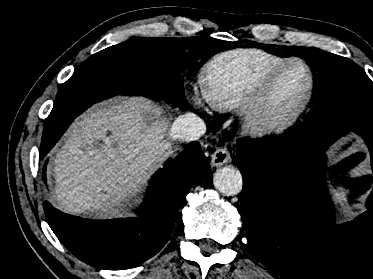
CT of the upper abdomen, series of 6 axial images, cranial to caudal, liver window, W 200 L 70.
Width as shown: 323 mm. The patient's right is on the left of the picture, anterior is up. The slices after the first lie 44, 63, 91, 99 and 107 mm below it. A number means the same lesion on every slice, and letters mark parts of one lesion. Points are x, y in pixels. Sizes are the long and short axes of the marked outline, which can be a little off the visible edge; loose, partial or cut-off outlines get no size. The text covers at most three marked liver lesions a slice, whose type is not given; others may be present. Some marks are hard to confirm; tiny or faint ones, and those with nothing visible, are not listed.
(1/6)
This slice shows at least three marked liver lesions. (1) Hypoattenuating lesion, in the right lobe, at (98, 144). (2) Hypoattenuating focal lesion, 0.6 cm, in the right hepatic lobe, at (114, 144). (3) Hypoattenuating lesion, 0.5 cm, in the right hepatic lobe, at (109, 133). At this size, lesions 2 and 3 are too small to characterize. Lesion 1 measures about 55 HU against about 85 HU in the liver around it.
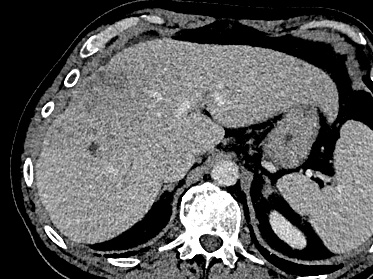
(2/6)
Two focal liver lesions are marked on this slice. (4) Mildly hypoattenuating mass lesion mainly in the right lobe, at (94, 92). (5) Hypoattenuating focal lesion, 1.0 x 1.0 cm, in the right lobe, at (93, 148). Lesion 4 measures about 65 HU against about 75 HU in the liver around it.
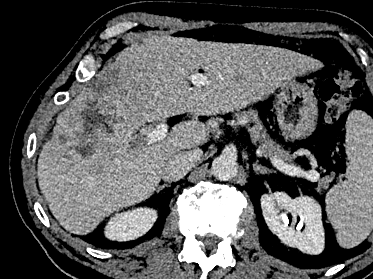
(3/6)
This slice shows at least two marked liver lesions. (4) Large hypoattenuating mass lesion, in the right lobe, at (96, 118). (6) 1.7 x 1.4 cm hypoattenuating lesion in the right lobe, at (139, 140). Lesion 4 is hypoattenuating to the liver parenchyma by about 25 HU (55 versus 80 HU). It may consist of adjoining lesions.
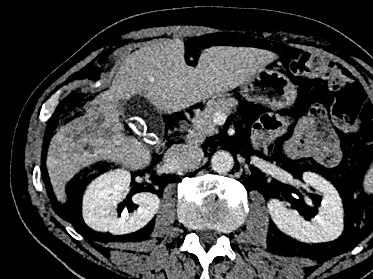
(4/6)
(4) A slightly hypoattenuating lesion is seen in the right hepatic lobe; it measures about 4.5 x 3.8 cm on this slice. It measures about 65 HU against about 80 HU in the liver around it.
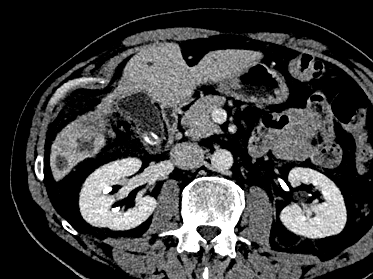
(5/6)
Three focal liver lesions are marked on this slice. (4) Hypoattenuating mass lesion in the right lobe, abutting the liver capsule, at (89, 129). This slice passes near its lower end. (7) 1.3 x 1.2 cm rounded hypoattenuating focal lesion in the right hepatic lobe, at (61, 162). (8) Hypoattenuating lesion, 0.4 cm, in the liver, at (150, 63). At this size, lesion 8 is too small to characterize. Lesion 4 is hypoattenuating to the liver parenchyma by about 25 HU (60 versus 85 HU).
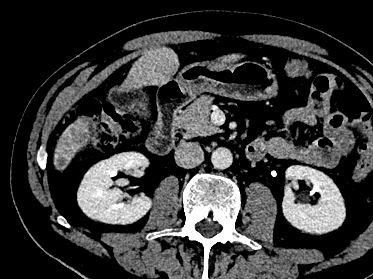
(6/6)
(7) There is a hypoattenuating lesion in the right lobe. It is larger on the slices above. Position: (61, 162).
IMPRESSION: The scan holds more than 15 marked liver lesions.